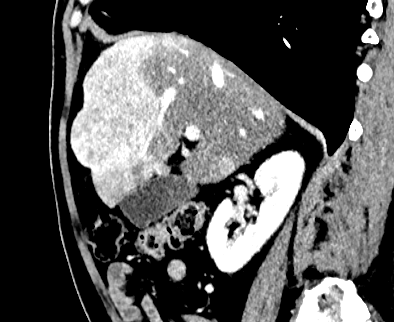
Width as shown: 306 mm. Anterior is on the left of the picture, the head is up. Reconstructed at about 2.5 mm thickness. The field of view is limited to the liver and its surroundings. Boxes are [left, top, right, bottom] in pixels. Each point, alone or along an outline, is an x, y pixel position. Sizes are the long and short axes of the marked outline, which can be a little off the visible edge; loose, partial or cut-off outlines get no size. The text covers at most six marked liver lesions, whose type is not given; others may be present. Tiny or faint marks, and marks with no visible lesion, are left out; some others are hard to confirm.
CT of the upper abdomen, sagittal reconstruction, liver window.
{"findings": "There are at least three marked areas on this plane; they are parts of at least two liver lesions. (1a) Large hyperattenuating part, mostly in the left hepatic lobe, abutting the liver capsule, at (106, 142). (2) Hyperattenuating lesion in the right liver lobe, abutting the liver capsule, at (227, 165). (1b) Part, in the liver, at (136, 171).", "impression": "Multiple liver lesions in both lobes."}